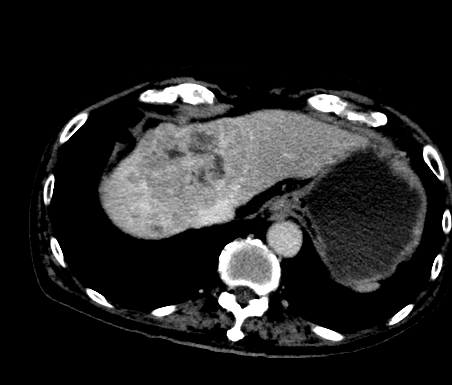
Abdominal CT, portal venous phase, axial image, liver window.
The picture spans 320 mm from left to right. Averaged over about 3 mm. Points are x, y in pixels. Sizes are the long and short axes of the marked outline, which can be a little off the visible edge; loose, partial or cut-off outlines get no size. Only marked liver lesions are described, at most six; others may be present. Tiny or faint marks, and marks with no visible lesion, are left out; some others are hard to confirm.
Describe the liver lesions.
A large heterogeneously enhancing lesion is seen in the liver.
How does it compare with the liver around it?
Its values run from about 60 to 130 HU.
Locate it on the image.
It lies at (180, 175).